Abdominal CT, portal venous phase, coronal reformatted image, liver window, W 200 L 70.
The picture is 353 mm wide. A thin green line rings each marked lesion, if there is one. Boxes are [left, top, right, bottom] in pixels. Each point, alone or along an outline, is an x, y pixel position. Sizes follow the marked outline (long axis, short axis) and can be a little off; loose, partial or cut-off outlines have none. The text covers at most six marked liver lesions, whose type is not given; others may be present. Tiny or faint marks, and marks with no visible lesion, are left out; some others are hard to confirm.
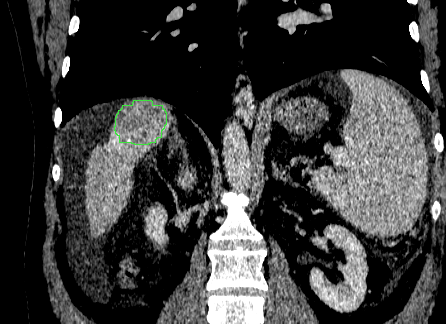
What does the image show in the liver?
A heterogeneously enhancing lesion is seen in the right hepatic lobe; it measures about 42 x 37 mm on this plane.